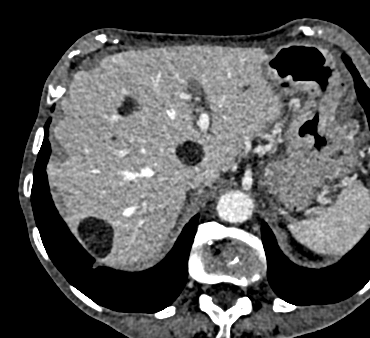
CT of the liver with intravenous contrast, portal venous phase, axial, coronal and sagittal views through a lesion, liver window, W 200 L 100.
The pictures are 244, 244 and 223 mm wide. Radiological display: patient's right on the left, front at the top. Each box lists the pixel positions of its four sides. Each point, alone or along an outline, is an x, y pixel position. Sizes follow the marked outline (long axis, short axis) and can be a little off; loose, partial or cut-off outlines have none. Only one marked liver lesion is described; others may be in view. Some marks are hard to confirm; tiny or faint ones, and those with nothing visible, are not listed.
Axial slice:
This slice shows an ovoid hypoattenuating focal lesion in the right hepatic lobe, posteriorly, subcapsular, about 28 by 20 mm. It is hypoattenuating to the liver parenchyma by about 95 HU (25 versus 120 HU). It is well circumscribed. Location on the image: left=78, top=218, right=112, bottom=255.
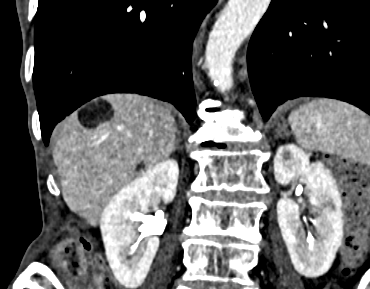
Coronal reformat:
24 by 18 mm. Its bounding box is left=78, top=100, right=112, bottom=128.
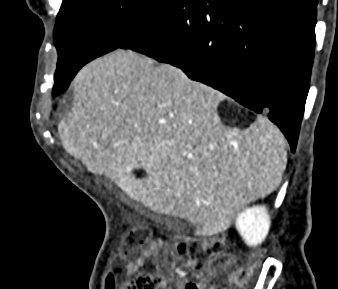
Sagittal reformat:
26 by 17 mm. Position: left=218, top=100, right=255, bottom=128.
Conclusion: The lesion has a longest axial diameter of 28 mm over all slices, spans 20 mm from top to bottom and holds about 5.6 mL.